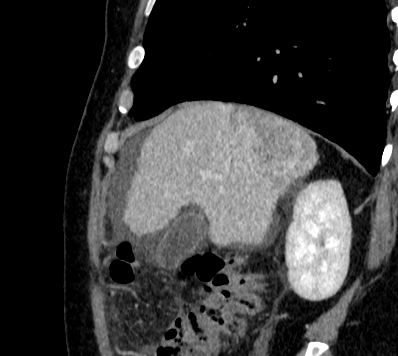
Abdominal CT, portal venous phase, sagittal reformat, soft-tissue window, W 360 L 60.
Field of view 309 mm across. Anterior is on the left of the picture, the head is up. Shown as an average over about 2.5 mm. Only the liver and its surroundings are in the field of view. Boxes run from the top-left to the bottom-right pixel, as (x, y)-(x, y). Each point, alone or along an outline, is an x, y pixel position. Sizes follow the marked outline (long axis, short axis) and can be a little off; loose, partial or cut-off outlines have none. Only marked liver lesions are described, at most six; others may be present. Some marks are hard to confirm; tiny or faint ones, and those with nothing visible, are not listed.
FINDINGS: There is a large lobulated hypoattenuating mass lesion in the right hepatic lobe. It measures about 95 HU against about 115 HU in the liver around it. It enhances unevenly, from about 65 to 130 HU. It could be a cluster of lesions or two adjacent lesions that have merged. It lies at (276, 145).
Impression: Large lobulated hypoattenuating mass lesion in the right hepatic lobe.